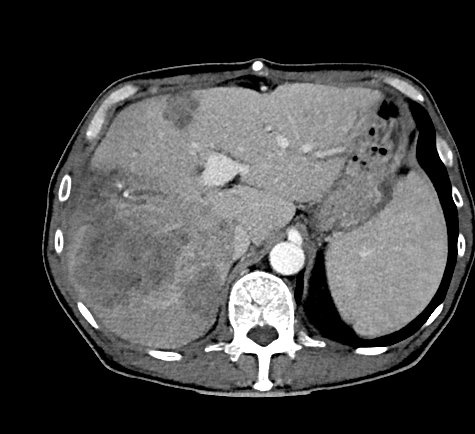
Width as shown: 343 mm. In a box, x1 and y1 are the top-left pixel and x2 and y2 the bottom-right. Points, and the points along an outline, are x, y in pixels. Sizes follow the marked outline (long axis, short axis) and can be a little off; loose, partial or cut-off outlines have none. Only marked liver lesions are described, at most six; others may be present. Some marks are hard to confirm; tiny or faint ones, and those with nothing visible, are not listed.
CT of the liver, axial image, liver window.
{"findings": "There are at least four marked areas on this slice; they are parts of at least two liver lesions. (1a) Lobulated slightly hypoattenuating part in the right liver lobe, 9.4 x 8.4 cm overall, within x1=74 y1=179 x2=193 y2=306. (1b) Slightly hypoattenuating part, 3.9 x 3.2 cm, mainly in the right lobe, within x1=181 y1=267 x2=224 y2=320. (2) Rounded hypoattenuating mass, 3.2 x 2.7 cm, in the liver, within x1=162 y1=86 x2=199 y2=129. (1c) Mildly hypoattenuating part, in the liver, at (220, 234).", "appearance": "Part 1a's attenuation is about 55 HU; the adjacent liver is about 70 HU. It could be a cluster of lesions or two adjacent lesions that have merged.", "impression": "Multiple liver lesions, up to 9.4 cm here. All are hypoattenuating to the liver."}